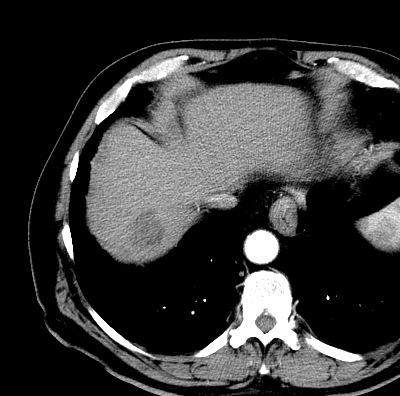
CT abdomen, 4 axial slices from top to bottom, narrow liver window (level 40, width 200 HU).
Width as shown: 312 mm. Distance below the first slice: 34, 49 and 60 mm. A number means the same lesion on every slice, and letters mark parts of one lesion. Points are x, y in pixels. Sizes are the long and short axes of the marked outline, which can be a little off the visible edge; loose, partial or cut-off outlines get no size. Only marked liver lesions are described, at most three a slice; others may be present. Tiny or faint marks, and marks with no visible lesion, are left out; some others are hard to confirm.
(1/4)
(1) This slice shows a mildly hypoattenuating lesion in the right hepatic lobe, about 2.6 x 2.6 cm. It measures about 40 HU against about 55 HU in the liver around it.
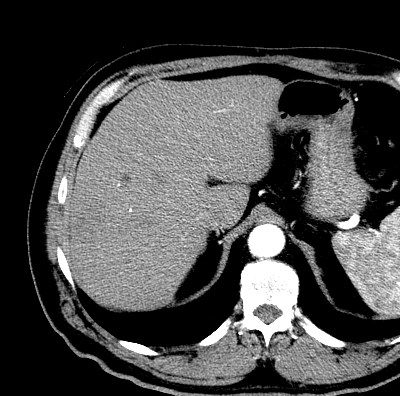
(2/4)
(2) Hypoattenuating lesion in the right hepatic lobe, about 0.7 cm. At this size it is too small to characterize. Position: (125, 178).
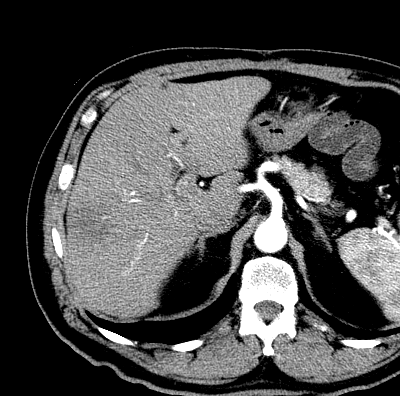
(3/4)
At least two marked liver lesions are seen on this slice. (3) Slightly hypoattenuating lesion, in the right liver lobe, at (91, 223). (4) Hypoattenuating focal lesion in the liver, at (164, 86). Lesion 3 is hypoattenuating to the liver parenchyma by about 15 HU (45 versus 60 HU).
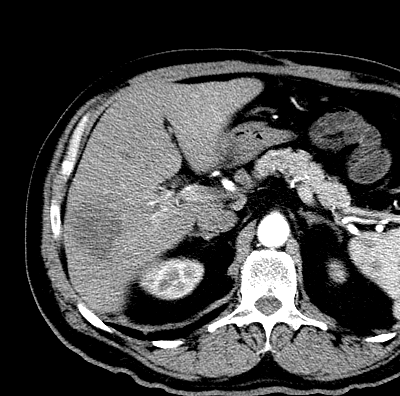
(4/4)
(3) This slice shows a rounded hypoattenuating lesion in the right liver lobe, about 4.9 x 4.3 cm. It is hypoattenuating to the liver parenchyma by about 20 HU (40 versus 60 HU).
Conclusion: Four marked liver lesions are seen on these slices.